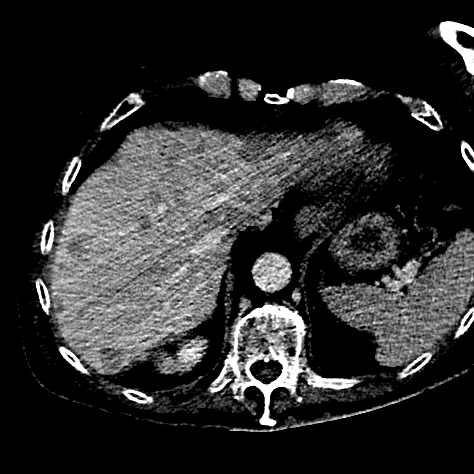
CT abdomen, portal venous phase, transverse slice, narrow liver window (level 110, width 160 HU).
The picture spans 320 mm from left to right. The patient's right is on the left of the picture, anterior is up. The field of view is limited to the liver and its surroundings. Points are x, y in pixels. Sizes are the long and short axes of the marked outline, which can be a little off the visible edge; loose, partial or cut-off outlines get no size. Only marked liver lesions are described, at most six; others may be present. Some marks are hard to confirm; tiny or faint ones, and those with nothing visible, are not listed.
{"findings": "There are four marked areas on this slice; they are parts of three liver lesions. (1a) Round hypoattenuating part, in the right hepatic lobe, at (78, 247). This slice passes near its upper end. (2) Round hypoattenuating lesion, 16 x 15 mm, in the right lobe, posteriorly, at (110, 357). (3) Hypoattenuating focal lesion, in the left lobe, at (248, 152). (1b) Hypoattenuating part, in the right lobe, at (144, 224). This slice passes near its upper end.", "appearance": "Part 1a's attenuation is about 100 HU; the adjacent liver is about 125 HU.", "impression": "Multiple liver lesions in both lobes. All are hypoattenuating to the liver."}